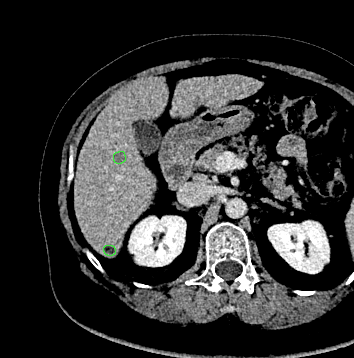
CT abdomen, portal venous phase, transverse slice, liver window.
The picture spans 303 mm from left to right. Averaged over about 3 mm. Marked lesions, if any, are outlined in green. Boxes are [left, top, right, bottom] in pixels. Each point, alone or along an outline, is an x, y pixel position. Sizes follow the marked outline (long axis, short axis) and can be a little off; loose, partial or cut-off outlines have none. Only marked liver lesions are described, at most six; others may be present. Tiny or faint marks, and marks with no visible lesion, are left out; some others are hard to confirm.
On this image: This slice shows two marked liver lesions. (1) 1.0 x 1.0 cm rounded hypoattenuating lesion in the right liver lobe, at (119, 157). (2) Hypoattenuating focal lesion, 1.0 x 0.8 cm, in the right lobe, toward the back, at (109, 250). Lesion 1 measures about 55 HU against about 75 HU in the liver around it.
Summary: Multiple liver lesions in the right lobe, up to 1.0 cm here.